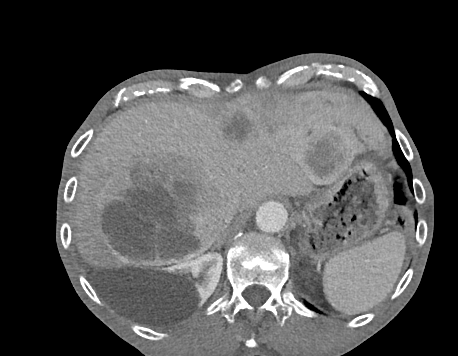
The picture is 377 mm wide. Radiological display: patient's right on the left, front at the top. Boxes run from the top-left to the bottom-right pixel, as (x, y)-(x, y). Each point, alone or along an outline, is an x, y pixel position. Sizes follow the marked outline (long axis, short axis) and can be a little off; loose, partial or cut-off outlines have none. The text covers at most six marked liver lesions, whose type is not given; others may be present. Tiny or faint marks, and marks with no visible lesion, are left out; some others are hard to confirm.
Portal venous CT of the liver, axial image, abdominal window (level 60, width 360 HU).
On this image: Three focal liver lesions are marked on this slice. (1) Hypoattenuating lesion, 103 by 91 mm, mainly in the right lobe, within (101, 153)-(222, 263). (2) 39 by 33 mm rounded hypoattenuating lesion in the left liver lobe, within (305, 132)-(346, 177). (3) Rounded poorly enhancing, hypoattenuating focal lesion, 26 by 26 mm, in the left lobe, within (221, 111)-(252, 141). Lesion 1 is hypoattenuating to the liver parenchyma by about 50 HU (40 versus 90 HU). It enhances only in part, measuring from about 15 to 90 HU.
Conclusion: Multiple liver lesions in both lobes, up to 10.3 cm here. All are hypoattenuating to the liver.